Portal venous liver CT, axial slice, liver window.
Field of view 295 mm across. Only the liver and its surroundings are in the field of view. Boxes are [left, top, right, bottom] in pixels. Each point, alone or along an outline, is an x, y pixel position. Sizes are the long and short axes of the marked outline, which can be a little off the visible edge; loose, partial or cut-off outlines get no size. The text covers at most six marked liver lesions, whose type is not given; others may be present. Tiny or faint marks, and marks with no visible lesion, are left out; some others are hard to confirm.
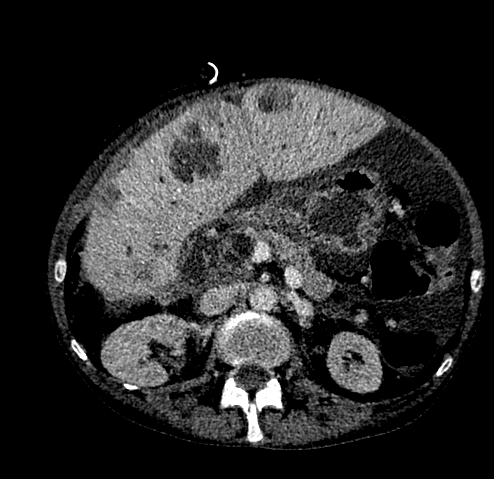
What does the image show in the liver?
Four focal liver lesions are marked on this slice. (1) Hypoattenuating lesion, mostly in the left hepatic lobe, at (196, 153). (2) Hypoattenuating, poorly enhancing focal lesion, in the left liver lobe, at (276, 102). (3) 17 x 12 mm ovoid hypoattenuating focal lesion in the right liver lobe, outline 109,187 115,188 120,193 120,198 114,208 102,213 99,211 99,199 104,190. (4) Hypoattenuating lesion in the right lobe, at (143, 271). It is larger on the slices below.
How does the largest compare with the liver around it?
Lesion 1 measures about 55 HU against about 100 HU in the liver around it. It enhances only in part, measuring from about 25 to 105 HU.